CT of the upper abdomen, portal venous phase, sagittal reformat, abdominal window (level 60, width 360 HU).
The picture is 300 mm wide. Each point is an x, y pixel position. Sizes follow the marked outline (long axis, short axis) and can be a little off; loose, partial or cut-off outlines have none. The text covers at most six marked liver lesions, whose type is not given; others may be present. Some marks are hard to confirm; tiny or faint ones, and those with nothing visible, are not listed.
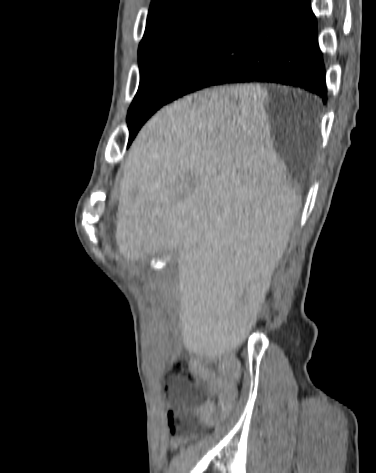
This plane shows at least three marked liver lesions. (1) 26 x 18 mm ovoid hypoattenuating lesion in the right liver lobe, at (184, 185). (2) 13 x 7 mm oval hypoattenuating lesion in the right lobe, toward the back, at (245, 296). (3) 8 x 6 mm hypoattenuating lesion in the right lobe, anteriorly, at (133, 193). At this size, lesion 3 is too small to characterize. Lesion 1 is hypoattenuating to the liver parenchyma by about 20 HU (80 versus 100 HU).